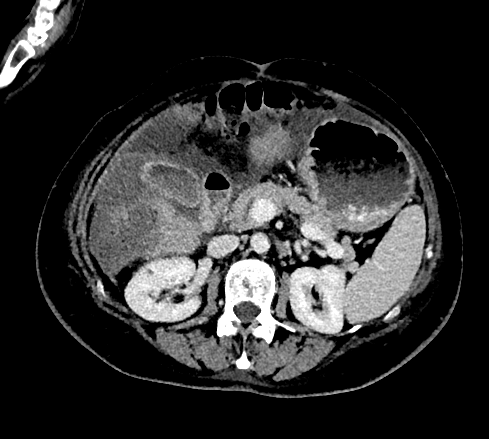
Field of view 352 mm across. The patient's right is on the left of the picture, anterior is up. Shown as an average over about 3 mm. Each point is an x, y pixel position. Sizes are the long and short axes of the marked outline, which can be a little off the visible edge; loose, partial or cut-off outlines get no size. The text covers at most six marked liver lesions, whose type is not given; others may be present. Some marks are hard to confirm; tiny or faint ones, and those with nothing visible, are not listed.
Abdominal CT, axial image, liver window, W 200 L 50.
A large hypoattenuating lesion is seen in the right hepatic lobe. It is larger on the slices above. It is hypoattenuating to the liver parenchyma by about 20 HU (30 versus 50 HU). Position: (126, 226).